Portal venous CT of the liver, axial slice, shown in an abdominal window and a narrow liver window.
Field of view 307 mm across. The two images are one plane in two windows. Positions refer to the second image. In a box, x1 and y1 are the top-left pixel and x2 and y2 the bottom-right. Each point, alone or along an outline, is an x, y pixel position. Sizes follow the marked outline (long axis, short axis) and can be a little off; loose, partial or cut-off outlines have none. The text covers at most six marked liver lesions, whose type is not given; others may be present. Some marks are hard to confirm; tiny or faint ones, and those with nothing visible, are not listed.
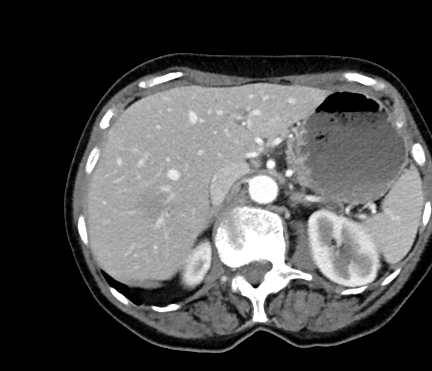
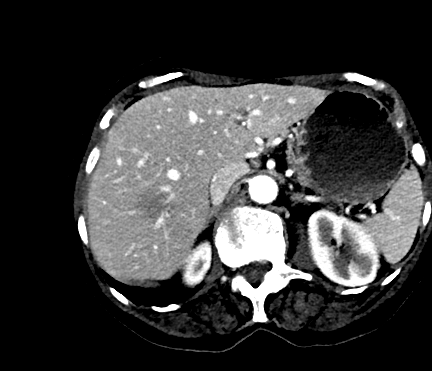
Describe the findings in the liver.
A hypoattenuating lesion is seen in the right lobe. It is larger on the slices above.
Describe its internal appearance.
Its attenuation is about 90 HU; the adjacent liver is about 115 HU.
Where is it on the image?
It lies at (155, 205).